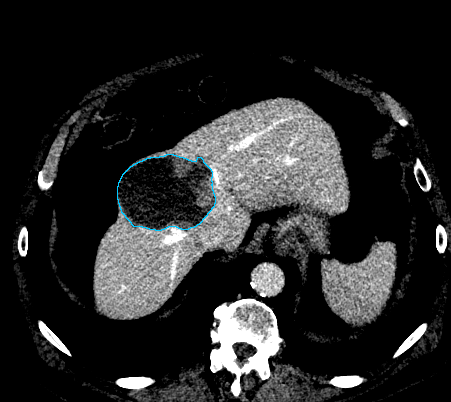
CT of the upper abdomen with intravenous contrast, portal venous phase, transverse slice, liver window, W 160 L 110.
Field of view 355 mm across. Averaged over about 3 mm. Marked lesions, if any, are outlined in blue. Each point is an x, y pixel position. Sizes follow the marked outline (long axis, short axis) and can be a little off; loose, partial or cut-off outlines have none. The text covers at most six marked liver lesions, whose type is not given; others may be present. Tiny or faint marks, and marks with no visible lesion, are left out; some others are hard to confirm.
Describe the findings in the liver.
Hypoattenuating lesion in the liver, abutting the liver capsule, about 77 by 60 mm.
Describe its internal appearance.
It measures about 40 HU against about 130 HU in the liver around it. It is partially enhancing. Its margin is well defined.